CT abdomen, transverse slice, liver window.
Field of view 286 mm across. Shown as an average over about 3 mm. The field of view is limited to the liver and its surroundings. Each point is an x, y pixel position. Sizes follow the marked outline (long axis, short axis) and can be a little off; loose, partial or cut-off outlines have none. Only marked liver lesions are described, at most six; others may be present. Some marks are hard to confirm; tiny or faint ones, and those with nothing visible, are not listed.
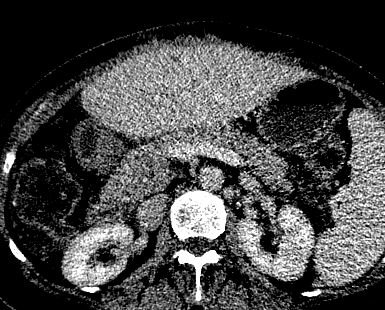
There is a hypoattenuating lesion in the liver, measuring about 5 x 3 mm. At this size it is too small to characterize. Position: (174, 58).